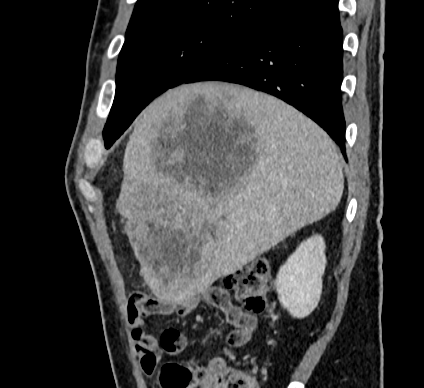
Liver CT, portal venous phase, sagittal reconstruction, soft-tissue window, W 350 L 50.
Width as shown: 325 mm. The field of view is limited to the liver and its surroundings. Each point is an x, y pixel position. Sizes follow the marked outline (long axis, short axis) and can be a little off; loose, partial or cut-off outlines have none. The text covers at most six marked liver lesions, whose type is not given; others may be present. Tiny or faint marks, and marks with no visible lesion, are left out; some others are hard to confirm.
FINDINGS: This plane shows three marked areas that join into one lesion outside it. (1a) Large hypoattenuating part, in the right hepatic lobe, at (208, 148). (1b) 9.4 x 6.4 cm ovoid hypoattenuating part in the right liver lobe, at (174, 241). (1c) Hypoattenuating part, 0.7 cm, in the right liver lobe, at (223, 217). Part 1a measures about 30 HU against about 85 HU in the liver around it. It is partially enhancing, ranging from about 5 to 70 HU.